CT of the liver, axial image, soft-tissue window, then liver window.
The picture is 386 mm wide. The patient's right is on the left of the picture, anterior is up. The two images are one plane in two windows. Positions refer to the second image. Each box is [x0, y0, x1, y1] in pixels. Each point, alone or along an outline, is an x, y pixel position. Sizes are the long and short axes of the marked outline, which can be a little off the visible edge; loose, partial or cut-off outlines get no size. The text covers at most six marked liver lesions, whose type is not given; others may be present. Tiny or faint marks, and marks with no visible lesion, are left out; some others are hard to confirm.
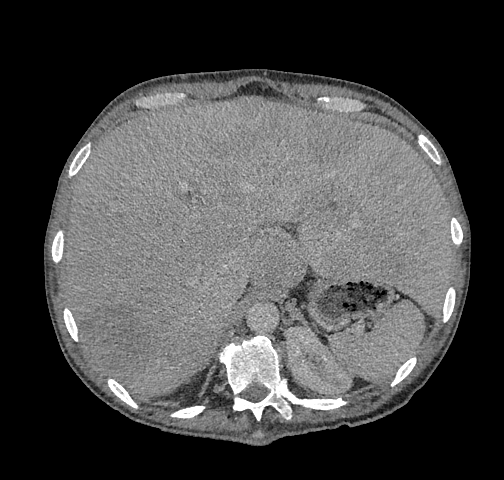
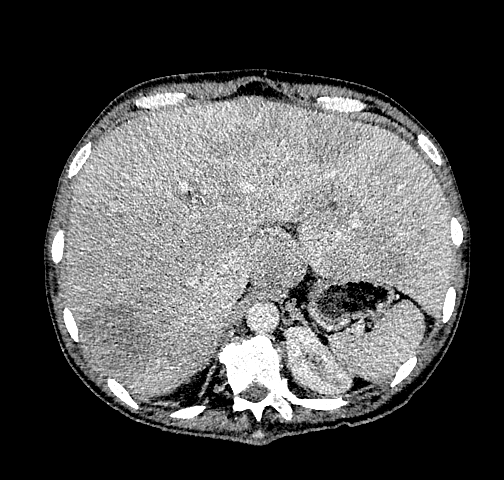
Findings: At least three marked liver lesions are seen on this slice. (1) Slightly hypoattenuating mass lesion in the right liver lobe, toward the back, at (114, 325). (2) Slightly hypoattenuating lesion in the left hepatic lobe, at (330, 205). (3) Faintly hypoattenuating lesion, 3.9 x 3.6 cm, in the left hepatic lobe, within [307, 120, 355, 164]. Lesion 1 is hypoattenuating to the liver parenchyma by about 15 HU (45 versus 60 HU).
Conclusion: Multiple liver lesions in both lobes. All are hypoattenuating to the liver.